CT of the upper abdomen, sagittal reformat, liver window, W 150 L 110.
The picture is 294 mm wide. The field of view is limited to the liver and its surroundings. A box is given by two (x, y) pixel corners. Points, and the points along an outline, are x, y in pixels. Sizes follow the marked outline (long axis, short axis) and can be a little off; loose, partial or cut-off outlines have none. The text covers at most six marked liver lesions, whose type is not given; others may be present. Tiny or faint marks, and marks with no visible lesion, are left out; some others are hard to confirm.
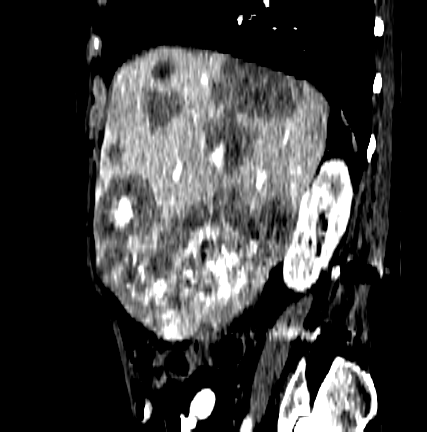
This plane shows three marked areas that join into one lesion outside it. (1a) Large heterogeneous part in the liver, subcapsular, at (221, 247). (1b) Lobulated hypoattenuating part in the liver, subcapsular, 8.2 x 6.2 cm overall, within (205, 57)-(298, 174). (1c) Hypoattenuating part, 5.2 x 2.9 cm overall, in the liver, within (144, 57)-(184, 130). Part 1a could be a cluster of lesions or two adjacent lesions that have merged.